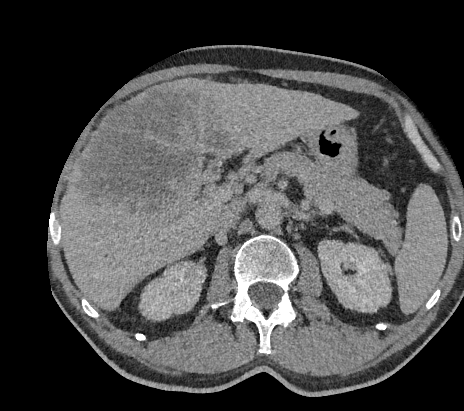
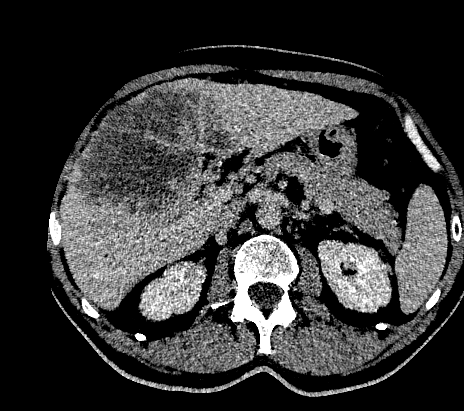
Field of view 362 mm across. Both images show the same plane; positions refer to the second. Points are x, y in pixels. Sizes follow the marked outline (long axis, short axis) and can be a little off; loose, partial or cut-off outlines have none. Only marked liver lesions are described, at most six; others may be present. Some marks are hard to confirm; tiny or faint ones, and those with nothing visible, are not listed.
Abdominal CT, transverse slice, shown in an abdominal window and a narrow liver window.
There is a hypoattenuating mass mostly in the right hepatic lobe, measuring about 127 x 87 mm. It measures about 40 HU against about 75 HU in the liver around it.